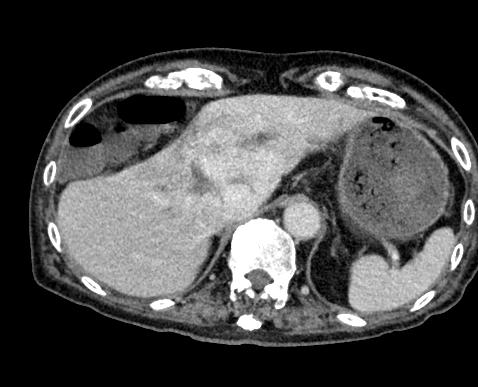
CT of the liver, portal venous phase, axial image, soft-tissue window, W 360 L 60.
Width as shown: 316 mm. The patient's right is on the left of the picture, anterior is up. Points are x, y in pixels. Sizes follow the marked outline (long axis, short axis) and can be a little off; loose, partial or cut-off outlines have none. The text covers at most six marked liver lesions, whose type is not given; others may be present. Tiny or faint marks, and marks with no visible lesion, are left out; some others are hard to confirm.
On this image: A large lesion with heterogeneous enhancement is seen in the liver. It ranges from about 70 to 180 HU. Position: (227, 171).
Impression: Large lesion with heterogeneous enhancement in the liver.